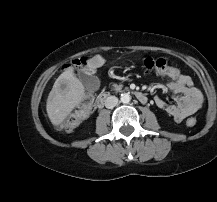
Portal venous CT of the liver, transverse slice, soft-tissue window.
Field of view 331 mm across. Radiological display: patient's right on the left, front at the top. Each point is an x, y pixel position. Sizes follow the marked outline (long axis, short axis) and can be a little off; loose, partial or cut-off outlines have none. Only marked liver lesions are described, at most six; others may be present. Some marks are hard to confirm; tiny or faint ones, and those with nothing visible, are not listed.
This slice shows a rounded hypoattenuating lesion in the right hepatic lobe. It is larger on the slices above. It measures about 65 HU against about 90 HU in the liver around it. Location on the image: (63, 87).